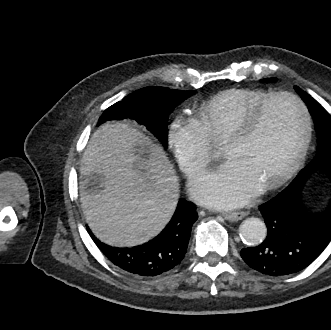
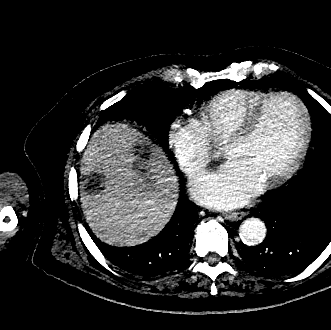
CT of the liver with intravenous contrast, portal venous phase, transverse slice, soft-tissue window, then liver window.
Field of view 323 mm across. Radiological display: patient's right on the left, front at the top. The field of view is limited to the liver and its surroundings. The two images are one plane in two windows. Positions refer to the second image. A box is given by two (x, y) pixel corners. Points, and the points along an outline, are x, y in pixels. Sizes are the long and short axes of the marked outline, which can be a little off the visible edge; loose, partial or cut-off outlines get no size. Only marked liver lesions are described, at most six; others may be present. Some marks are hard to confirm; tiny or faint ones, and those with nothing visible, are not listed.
This slice shows two marked liver lesions. (1) Hypoattenuating, poorly enhancing lesion, mostly in the right hepatic lobe, at (143, 151). (2) Hypoattenuating focal lesion, 25 by 24 mm, in the right lobe, within (81, 171)-(106, 194). Lesion 1's attenuation is about 45 HU; the adjacent liver is about 75 HU.